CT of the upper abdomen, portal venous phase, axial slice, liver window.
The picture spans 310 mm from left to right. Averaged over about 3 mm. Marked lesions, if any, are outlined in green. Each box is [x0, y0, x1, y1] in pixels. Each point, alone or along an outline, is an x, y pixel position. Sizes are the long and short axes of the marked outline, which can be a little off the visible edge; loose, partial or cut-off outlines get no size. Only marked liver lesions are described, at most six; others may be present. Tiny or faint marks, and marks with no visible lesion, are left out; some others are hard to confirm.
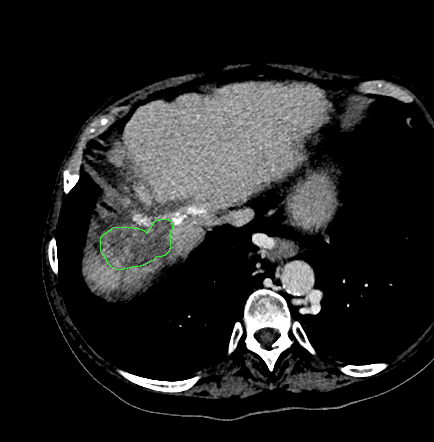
{"findings": "Hypoattenuating mass lesion in the right lobe, about 54 by 30 mm.", "appearance": "It is hypoattenuating to the liver parenchyma by about 25 HU (55 versus 80 HU).", "impression": "Hypoattenuating mass lesion in the right lobe, 5.4 cm on this slice."}